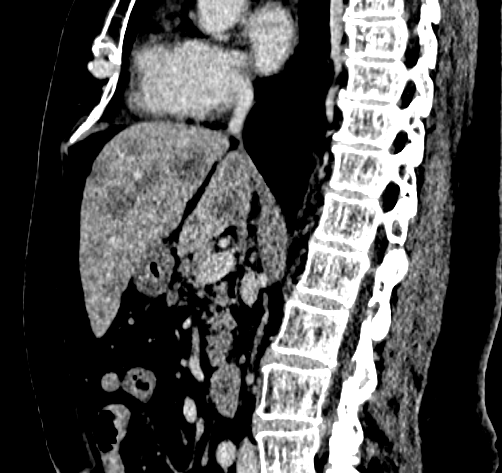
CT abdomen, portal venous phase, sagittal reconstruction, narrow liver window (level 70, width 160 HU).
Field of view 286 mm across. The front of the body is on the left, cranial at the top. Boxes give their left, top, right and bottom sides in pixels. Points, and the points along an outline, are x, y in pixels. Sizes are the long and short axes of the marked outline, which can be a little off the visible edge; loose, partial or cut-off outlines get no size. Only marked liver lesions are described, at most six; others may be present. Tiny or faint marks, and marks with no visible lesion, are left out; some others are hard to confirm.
Findings: This plane shows at least four marked liver lesions. (1) Hypoattenuating lesion in the left liver lobe, at (113, 203). (2) 2.3 x 2.1 cm rounded hypoattenuating lesion in the left liver lobe, subcapsular, outline (187, 146) (201, 147) (207, 158) (206, 171) (202, 178) (196, 183) (185, 183) (179, 180) (170, 169) (170, 161) (181, 149). (3) 2.1 x 2.0 cm round hypoattenuating focal lesion in the liver, outline (229, 189) (237, 191) (244, 200) (245, 211) (240, 222) (220, 222) (210, 209) (212, 198). (4) 1.3 x 1.2 cm rounded slightly hypoattenuating focal lesion in the left hepatic lobe, outline (128, 135) (132, 135) (140, 140) (142, 150) (139, 155) (128, 155) (124, 152) (122, 142). Lesion 1 measures about 60 HU against about 80 HU in the liver around it. It could be a cluster of lesions or two adjacent lesions that have merged.
Impression: Multiple liver lesions. All are hypoattenuating to the liver.